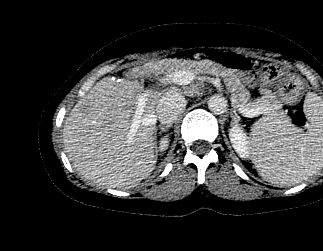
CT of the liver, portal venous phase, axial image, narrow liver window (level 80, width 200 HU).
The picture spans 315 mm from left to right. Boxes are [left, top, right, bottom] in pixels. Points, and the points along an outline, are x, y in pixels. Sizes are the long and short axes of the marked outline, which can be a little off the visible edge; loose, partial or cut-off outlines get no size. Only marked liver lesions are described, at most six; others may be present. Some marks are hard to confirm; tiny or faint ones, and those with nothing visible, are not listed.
Findings: This slice shows a slightly hypoattenuating lesion in the right lobe. It measures about 90 HU against about 105 HU in the liver around it. Location on the image: (85, 109).
IMPRESSION: Slightly hypoattenuating lesion in the right lobe.